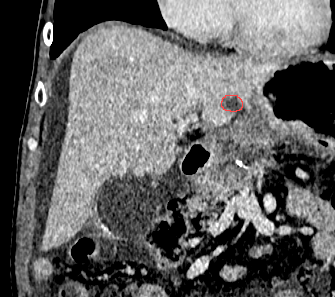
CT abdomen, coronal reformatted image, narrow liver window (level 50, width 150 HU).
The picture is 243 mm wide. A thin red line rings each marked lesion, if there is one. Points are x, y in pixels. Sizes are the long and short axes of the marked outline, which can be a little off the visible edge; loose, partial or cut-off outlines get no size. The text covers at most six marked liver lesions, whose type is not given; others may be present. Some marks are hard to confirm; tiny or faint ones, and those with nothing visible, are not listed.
FINDINGS: There is an oval hypoattenuating focal lesion in the left hepatic lobe, measuring about 1.5 x 1.1 cm. It measures about 25 HU against about 75 HU in the liver around it.
Impression: Oval hypoattenuating focal lesion, 1.5 cm, in the left hepatic lobe.